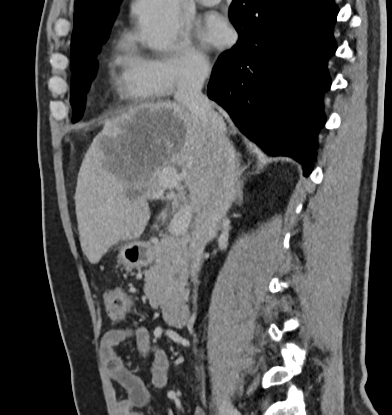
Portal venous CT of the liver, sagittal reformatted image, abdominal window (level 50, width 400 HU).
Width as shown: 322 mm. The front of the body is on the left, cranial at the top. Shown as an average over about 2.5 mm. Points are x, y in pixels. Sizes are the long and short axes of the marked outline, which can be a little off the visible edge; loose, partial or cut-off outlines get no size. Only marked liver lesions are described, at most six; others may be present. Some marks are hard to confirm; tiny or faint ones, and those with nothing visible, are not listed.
There is a large hypoattenuating, poorly enhancing lesion in the liver. Only its margin lies in this plane. It measures about 35 HU against about 85 HU in the liver around it. It lies at (148, 139).